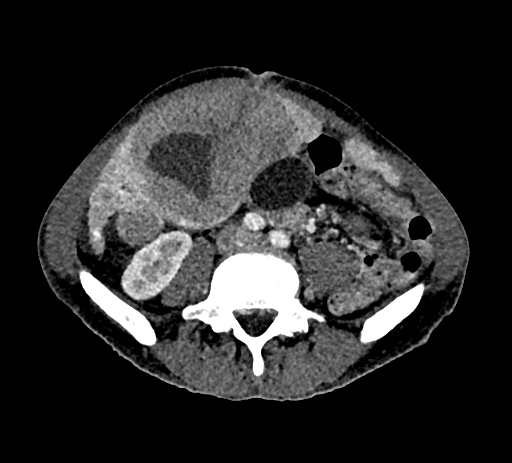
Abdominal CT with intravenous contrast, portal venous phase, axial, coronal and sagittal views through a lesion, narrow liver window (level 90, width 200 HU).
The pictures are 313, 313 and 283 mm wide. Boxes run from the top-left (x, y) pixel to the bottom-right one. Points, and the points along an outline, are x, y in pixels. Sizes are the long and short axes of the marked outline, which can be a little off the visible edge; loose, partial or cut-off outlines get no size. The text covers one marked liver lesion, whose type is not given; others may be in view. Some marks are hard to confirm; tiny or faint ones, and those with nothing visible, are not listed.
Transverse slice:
Large hypoattenuating mass in the liver. It is hypoattenuating to the liver parenchyma by about 25 HU (75 versus 100 HU). It is partially enhancing, ranging from about 25 to 95 HU. Location on the image: (202, 153).
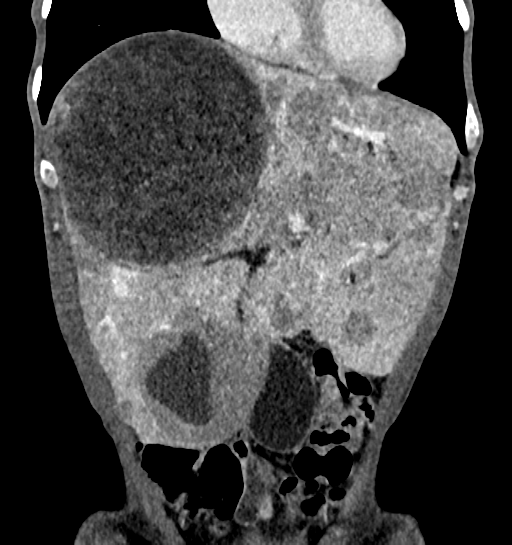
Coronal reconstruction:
8.8 x 8.1 cm. Its edge follows 186,306 197,308 203,319 243,330 262,347 260,380 249,406 242,407 245,424 229,431 221,446 170,446 162,441 149,413 150,401 140,400 141,379 133,378 145,342 157,342 158,330 178,330 177,316.
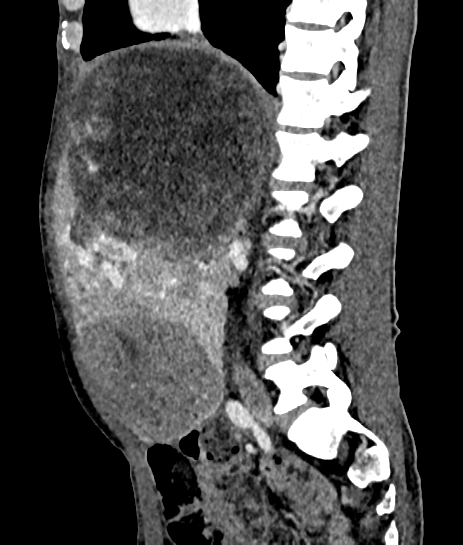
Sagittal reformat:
9.4 x 7.2 cm. Its edge follows 137,311 186,327 205,361 214,362 220,400 171,446 145,441 130,431 129,424 122,424 116,406 99,400 101,388 79,346 86,327 100,317 124,319.
Summary: Large hypoattenuating mass in the liver.